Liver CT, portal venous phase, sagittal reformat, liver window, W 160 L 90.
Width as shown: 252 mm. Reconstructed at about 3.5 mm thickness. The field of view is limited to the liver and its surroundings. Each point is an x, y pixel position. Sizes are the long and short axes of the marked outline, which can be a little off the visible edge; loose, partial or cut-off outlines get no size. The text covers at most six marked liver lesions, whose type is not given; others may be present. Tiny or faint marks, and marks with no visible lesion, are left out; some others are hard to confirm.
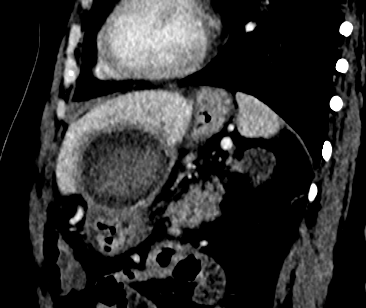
There is a rounded hypoattenuating, poorly enhancing lesion in the left lobe, measuring about 6.6 x 5.8 cm. It is hypoattenuating to the liver parenchyma by about 60 HU (50 versus 110 HU).